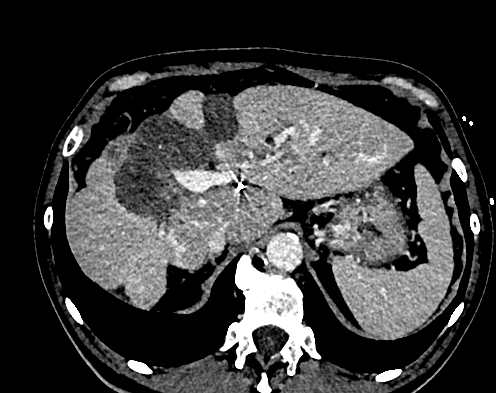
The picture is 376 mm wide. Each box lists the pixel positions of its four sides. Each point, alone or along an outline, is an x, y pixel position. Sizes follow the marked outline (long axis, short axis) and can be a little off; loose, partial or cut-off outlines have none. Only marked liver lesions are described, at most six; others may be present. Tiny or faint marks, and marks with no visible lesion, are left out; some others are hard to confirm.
CT of the upper abdomen with intravenous contrast, portal venous phase, axial image, liver window, W 180 L 90.
FINDINGS: A poorly enhancing, hypoattenuating lesion is seen in the liver; it measures about 116 x 71 mm overall on this slice. It measures about 50 HU against about 105 HU in the liver around it. Its outline is notched, as when neighboring lesions touch. It is well defined. Its edge follows (209, 96) (231, 99) (235, 115) (233, 134) (227, 138) (204, 139) (203, 154) (198, 162) (171, 171) (177, 205) (166, 220) (158, 221) (150, 215) (127, 209) (116, 196) (113, 176) (117, 164) (106, 156) (107, 146) (131, 136) (153, 118) (168, 118) (202, 134) (204, 104).
Conclusion: Poorly enhancing, hypoattenuating lesion in the liver, 11.6 cm on this slice.